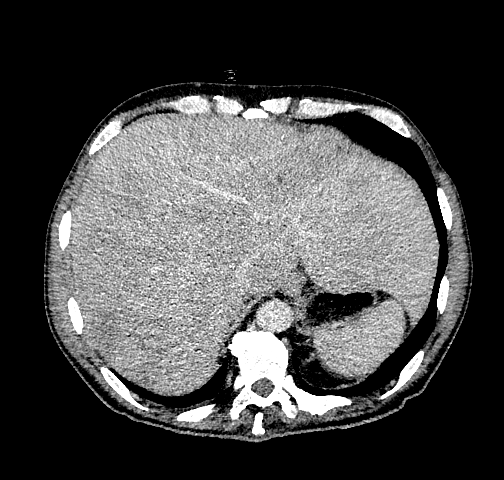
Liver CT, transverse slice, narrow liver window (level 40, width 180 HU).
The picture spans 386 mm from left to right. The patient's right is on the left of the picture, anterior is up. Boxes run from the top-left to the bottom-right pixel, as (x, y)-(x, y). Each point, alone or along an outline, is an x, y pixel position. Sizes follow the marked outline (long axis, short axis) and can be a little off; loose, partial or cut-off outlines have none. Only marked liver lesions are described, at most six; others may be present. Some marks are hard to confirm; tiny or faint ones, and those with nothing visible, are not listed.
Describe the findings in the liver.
This slice shows at least four marked areas, which belong to at least three liver lesions. (1) Large slightly hypoattenuating lesion, in the left liver lobe, at (263, 192). (2) Ovoid faintly hypoattenuating lesion, 3.8 x 2.6 cm, in the right hepatic lobe, toward the back, within (90, 304)-(124, 349). (3a) Slightly hypoattenuating part, in the left lobe, at (358, 214). It is larger on the slices below. (3b) Faintly hypoattenuating part, in the left liver lobe, at (357, 184). This slice passes near its upper end.
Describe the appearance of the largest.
Lesion 1 measures about 65 HU against about 75 HU in the liver around it.